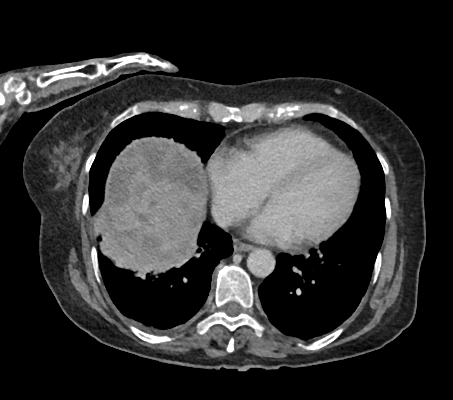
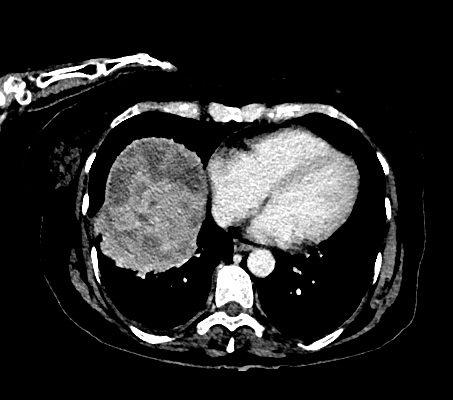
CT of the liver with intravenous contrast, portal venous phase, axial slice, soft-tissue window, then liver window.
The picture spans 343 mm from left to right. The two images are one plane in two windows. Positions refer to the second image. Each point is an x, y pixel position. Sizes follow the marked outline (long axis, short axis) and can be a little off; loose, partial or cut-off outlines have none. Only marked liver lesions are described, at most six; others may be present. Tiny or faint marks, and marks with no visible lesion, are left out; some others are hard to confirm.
On this image: This slice shows at least three marked areas, which belong to at least two liver lesions. (1a) Large hypoattenuating part in the liver, abutting the liver capsule, at (159, 162). (1b) Lobulated hypoattenuating part in the right hepatic lobe, at (150, 245). (2) 10 by 7 mm oval hypoattenuating lesion in the right hepatic lobe, at (144, 218). Part 1a is hypoattenuating to the liver parenchyma by about 25 HU (45 versus 70 HU). Its outline is notched, as when neighboring lesions touch.
IMPRESSION: Multiple liver lesions. All are hypoattenuating to the liver.